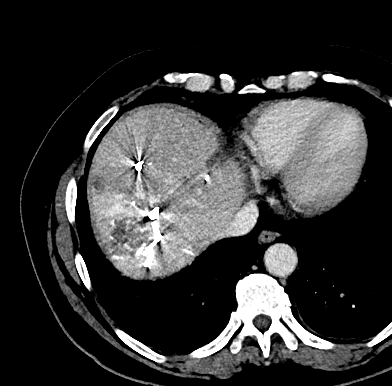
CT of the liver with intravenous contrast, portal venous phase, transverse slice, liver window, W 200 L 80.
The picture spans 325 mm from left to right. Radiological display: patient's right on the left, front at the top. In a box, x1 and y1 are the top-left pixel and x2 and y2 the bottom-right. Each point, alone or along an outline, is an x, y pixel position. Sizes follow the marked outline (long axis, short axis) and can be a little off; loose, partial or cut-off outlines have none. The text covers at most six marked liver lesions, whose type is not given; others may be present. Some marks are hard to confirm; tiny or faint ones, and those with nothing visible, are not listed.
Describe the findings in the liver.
There is a large lesion in the right lobe.
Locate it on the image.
Location on the image: (142, 242).